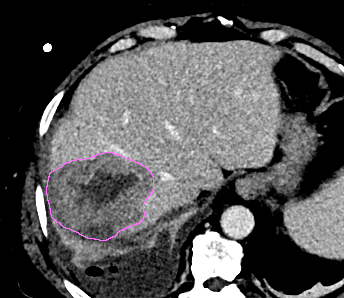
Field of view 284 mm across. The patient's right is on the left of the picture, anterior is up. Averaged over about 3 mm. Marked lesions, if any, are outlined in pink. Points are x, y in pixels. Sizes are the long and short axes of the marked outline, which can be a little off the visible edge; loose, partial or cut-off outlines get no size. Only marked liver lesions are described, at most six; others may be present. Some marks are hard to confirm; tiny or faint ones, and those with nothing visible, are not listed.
CT abdomen with intravenous contrast, portal venous phase, transverse slice, liver window.
There is a hypoattenuating lesion in the right liver lobe, measuring about 8.9 x 7.0 cm. It measures about 65 HU against about 100 HU in the liver around it. It enhances only in part, measuring from about 25 to 85 HU.